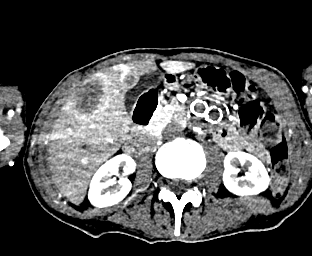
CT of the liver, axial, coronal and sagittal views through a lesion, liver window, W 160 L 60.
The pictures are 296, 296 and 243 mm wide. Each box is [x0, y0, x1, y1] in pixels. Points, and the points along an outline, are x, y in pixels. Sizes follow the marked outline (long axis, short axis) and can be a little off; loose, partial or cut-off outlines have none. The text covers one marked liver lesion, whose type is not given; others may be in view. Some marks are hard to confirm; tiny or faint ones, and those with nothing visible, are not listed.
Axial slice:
A hypoattenuating lesion is seen in the right lobe; it measures about 36 by 28 mm on this slice. It measures about 55 HU against about 100 HU in the liver around it. It lies within [73, 80, 103, 114].
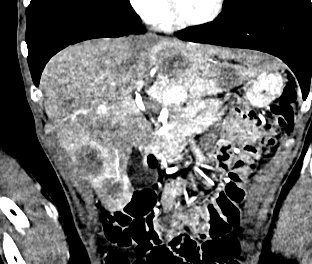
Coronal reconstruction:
32 by 31 mm. Location on the image: [73, 145, 103, 175].
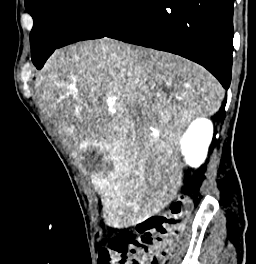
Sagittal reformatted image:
36 by 27 mm. It lies within [79, 145, 114, 175].
Summary: The lesion has a longest axial diameter of 36 mm over all slices, spans 29 mm from top to bottom and holds about 15 mL.